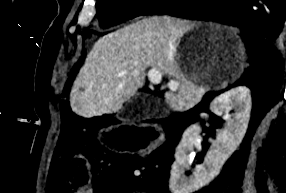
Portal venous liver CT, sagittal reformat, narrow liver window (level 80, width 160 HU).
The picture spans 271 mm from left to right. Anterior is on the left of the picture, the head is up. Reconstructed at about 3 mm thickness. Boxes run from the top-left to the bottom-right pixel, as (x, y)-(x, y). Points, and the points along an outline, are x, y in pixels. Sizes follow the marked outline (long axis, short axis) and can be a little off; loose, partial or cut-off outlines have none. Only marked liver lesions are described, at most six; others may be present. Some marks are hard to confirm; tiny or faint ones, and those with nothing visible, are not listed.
This plane shows two marked liver lesions. (1) 66 by 64 mm hypoattenuating mass in the right liver lobe, outline (204, 22) (218, 23) (230, 27) (231, 29) (234, 30) (237, 33) (240, 40) (243, 53) (243, 66) (239, 75) (231, 82) (226, 83) (225, 85) (215, 89) (208, 89) (195, 85) (181, 71) (175, 57) (177, 45) (180, 38) (186, 32) (190, 30) (192, 27). (2) Hypoattenuating focal lesion, 6 mm, in the liver, within (78, 87)-(84, 91). Lesion 2 is too small to characterize. Lesion 1 measures about 30 HU against about 90 HU in the liver around it.